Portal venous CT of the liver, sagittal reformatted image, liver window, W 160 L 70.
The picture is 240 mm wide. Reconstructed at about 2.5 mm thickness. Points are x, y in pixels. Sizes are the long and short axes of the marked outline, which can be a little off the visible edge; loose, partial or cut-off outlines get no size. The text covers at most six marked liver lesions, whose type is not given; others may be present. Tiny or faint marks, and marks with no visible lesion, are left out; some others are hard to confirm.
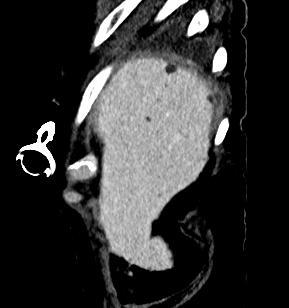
At least two marked liver lesions are seen on this plane. (1) 0.9 cm hypoattenuating focal lesion in the right lobe, at (170, 68). (2) Hypoattenuating focal lesion, 0.4 cm, in the right lobe, at (148, 119). Both are too small to characterize.